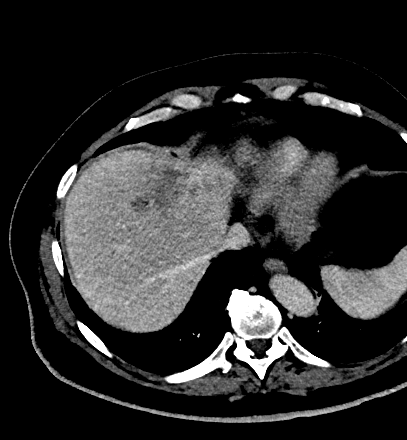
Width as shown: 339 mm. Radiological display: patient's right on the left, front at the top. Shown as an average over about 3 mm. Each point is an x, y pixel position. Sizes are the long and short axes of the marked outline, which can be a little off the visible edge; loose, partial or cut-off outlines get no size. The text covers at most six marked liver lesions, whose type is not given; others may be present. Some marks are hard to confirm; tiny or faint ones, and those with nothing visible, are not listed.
Liver CT with intravenous contrast, portal venous phase, transverse slice, liver window, W 200 L 90.
On this image: This slice shows three marked areas that join into one lesion outside it. (1a) Hypoattenuating part, in the liver, at (162, 185). It is larger on the slices below. (1b) Hypoattenuating part in the liver, at (219, 182). This slice passes near its upper end. (1c) Hypoattenuating part, in the liver, at (194, 190). This slice passes near its upper end. Part 1a measures about 70 HU against about 95 HU in the liver around it.